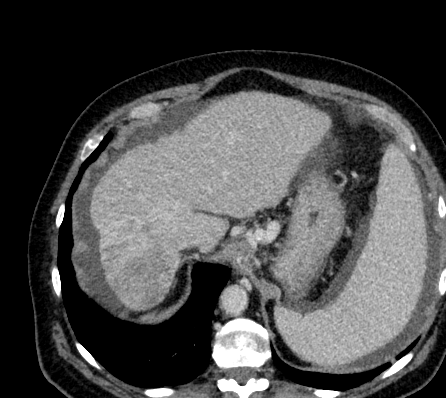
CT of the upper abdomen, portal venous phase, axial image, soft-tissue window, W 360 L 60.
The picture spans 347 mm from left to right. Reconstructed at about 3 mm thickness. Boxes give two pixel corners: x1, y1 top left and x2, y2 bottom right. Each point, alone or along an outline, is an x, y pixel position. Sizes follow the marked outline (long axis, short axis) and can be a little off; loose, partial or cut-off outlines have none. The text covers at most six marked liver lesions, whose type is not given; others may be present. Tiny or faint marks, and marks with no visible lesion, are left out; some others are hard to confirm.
On this image: A large hypoattenuating lesion is seen mainly in the right lobe. It is hypoattenuating to the liver parenchyma by about 25 HU (90 versus 115 HU). Position: (141, 270).
IMPRESSION: Large hypoattenuating lesion mainly in the right lobe.